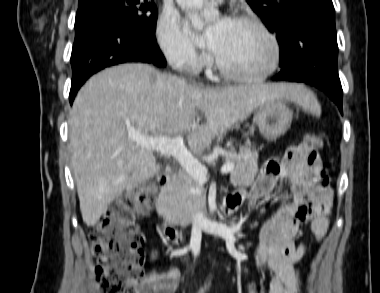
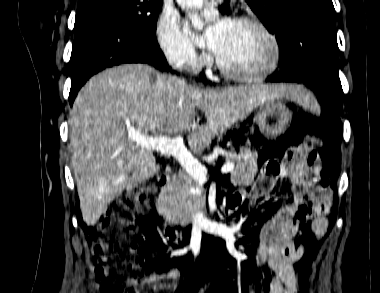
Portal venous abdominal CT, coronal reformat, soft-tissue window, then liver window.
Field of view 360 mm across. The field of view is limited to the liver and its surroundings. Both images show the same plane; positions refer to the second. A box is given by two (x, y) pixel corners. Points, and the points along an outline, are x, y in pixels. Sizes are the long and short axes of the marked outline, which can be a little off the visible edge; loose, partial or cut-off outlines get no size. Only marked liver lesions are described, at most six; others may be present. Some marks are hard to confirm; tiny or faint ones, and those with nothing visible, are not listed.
Description: This plane shows a hypoattenuating focal lesion in the liver, about 10 by 8 mm. It measures about 70 HU against about 105 HU in the liver around it. It lies within (149, 74)-(156, 83).
IMPRESSION: Hypoattenuating focal lesion in the liver, up to 1.0 cm here.